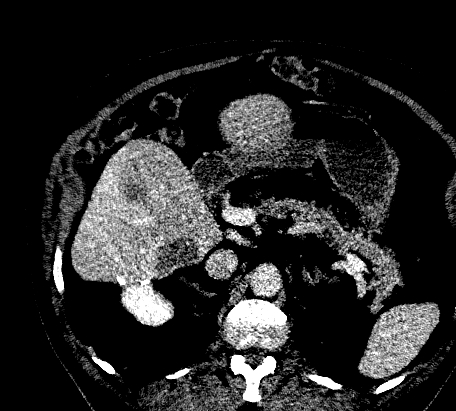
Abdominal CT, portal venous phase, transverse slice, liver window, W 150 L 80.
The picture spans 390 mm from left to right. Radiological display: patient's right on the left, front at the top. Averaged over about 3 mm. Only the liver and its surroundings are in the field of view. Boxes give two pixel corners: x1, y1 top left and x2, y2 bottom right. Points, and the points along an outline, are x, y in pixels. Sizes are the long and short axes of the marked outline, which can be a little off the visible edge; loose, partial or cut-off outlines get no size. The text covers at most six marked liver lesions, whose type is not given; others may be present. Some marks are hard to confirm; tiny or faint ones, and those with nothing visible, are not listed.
{"findings": "Two marked liver lesions are seen on this slice. (1) Oval poorly enhancing, hypoattenuating mass, 41 x 26 mm, mostly in the right hepatic lobe, subcapsular, outline 176,239 192,240 198,248 199,257 193,263 175,268 165,274 159,274 155,267 157,262 158,249 166,243. (2) Rounded hypoattenuating lesion, in the right lobe, at (134, 189). It is larger on the slices above.", "appearance": "Lesion 1 measures about 45 HU against about 95 HU in the liver around it.", "impression": "Multiple liver lesions in the right lobe, up to 4.1 cm here."}